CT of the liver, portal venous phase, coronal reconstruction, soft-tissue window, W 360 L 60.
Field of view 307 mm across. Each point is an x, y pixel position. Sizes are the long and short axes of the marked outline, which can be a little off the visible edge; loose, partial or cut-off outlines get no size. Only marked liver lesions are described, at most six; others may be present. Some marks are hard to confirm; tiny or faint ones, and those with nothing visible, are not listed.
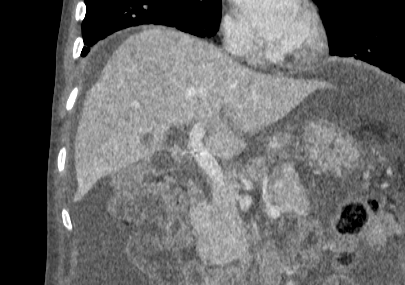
{"findings": "A rounded hypoattenuating, poorly enhancing lesion is seen in the right hepatic lobe; it measures about 12 x 10 mm on this plane.", "appearance": "It is hypoattenuating to the liver parenchyma by about 50 HU (55 versus 105 HU).", "position": "(146, 139).", "impression": "Rounded hypoattenuating, poorly enhancing lesion, 1.2 cm, in the right hepatic lobe."}